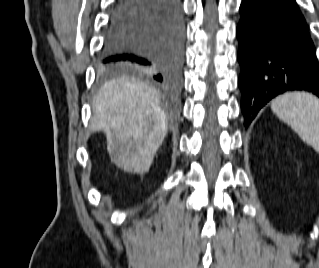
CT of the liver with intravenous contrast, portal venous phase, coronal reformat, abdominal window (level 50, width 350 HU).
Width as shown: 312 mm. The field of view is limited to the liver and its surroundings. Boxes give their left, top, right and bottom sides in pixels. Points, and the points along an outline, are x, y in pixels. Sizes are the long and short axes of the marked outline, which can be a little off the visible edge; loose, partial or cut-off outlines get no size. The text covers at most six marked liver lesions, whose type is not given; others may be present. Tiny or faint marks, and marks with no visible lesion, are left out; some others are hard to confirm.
{"findings": "Large hypoattenuating mass in the right lobe, subcapsular.", "appearance": "Its attenuation is about 80 HU; the adjacent liver is about 100 HU. It shows heterogeneous contrast enhancement, from about 45 to 105 HU.", "position": "(131, 133).", "impression": "Large hypoattenuating mass in the right lobe on this plane."}